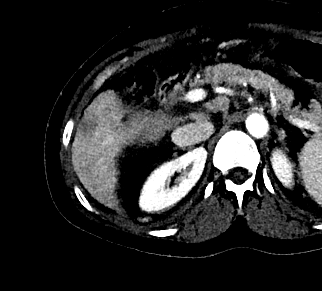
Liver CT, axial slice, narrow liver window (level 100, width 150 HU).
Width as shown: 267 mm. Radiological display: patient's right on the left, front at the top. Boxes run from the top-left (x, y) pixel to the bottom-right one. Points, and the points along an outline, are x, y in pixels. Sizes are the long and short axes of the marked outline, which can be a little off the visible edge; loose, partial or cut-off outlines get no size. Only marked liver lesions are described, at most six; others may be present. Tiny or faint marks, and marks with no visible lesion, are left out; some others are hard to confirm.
Description: Round hypoattenuating lesion in the right hepatic lobe, about 1.6 x 1.4 cm. It is hypoattenuating to the liver parenchyma by about 25 HU (85 versus 110 HU). Its edge follows 86,118 92,118 96,122 95,129 90,133 85,133 81,131 79,128 80,122.
Impression: Round hypoattenuating lesion, 1.6 cm, in the right hepatic lobe.